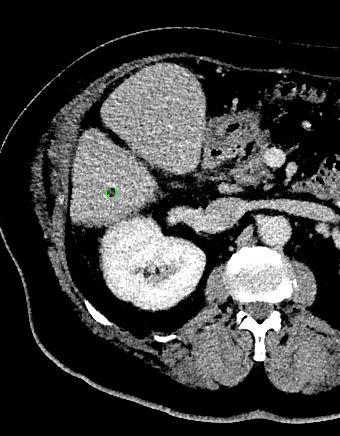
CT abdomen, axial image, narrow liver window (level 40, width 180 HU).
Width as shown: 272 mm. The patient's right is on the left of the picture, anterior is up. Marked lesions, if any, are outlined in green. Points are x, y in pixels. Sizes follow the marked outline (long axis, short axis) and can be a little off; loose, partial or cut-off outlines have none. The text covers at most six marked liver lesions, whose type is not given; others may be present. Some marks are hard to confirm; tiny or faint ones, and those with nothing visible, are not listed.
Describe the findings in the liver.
There is a hypoattenuating lesion in the right liver lobe, measuring about 8 mm. It is too small to characterize.